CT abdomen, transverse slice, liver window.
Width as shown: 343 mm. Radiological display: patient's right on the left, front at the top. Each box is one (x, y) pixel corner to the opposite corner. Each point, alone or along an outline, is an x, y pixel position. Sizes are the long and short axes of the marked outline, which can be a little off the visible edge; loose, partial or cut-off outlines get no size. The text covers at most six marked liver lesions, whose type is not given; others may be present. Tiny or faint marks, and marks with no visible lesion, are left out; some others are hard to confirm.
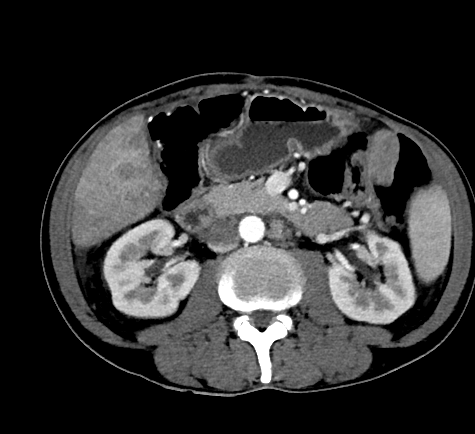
On this image: There is a slightly hypoattenuating lesion in the right hepatic lobe, measuring about 16 x 11 mm. It is hypoattenuating to the liver parenchyma by about 15 HU (65 versus 80 HU). Its edge follows 125,164 130,164 136,167 139,170 138,174 130,178 122,178 118,174 118,169 120,166.
Impression: Slightly hypoattenuating lesion, 1.6 cm, in the right hepatic lobe.